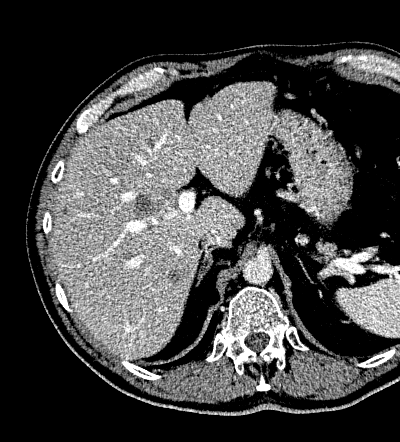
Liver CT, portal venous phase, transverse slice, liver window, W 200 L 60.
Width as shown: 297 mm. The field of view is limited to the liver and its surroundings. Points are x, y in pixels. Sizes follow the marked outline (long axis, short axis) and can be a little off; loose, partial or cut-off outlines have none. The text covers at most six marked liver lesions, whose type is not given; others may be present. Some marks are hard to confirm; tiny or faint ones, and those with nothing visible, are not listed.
This slice shows at least three marked liver lesions. (1) Hypoattenuating mass lesion, mostly in the right hepatic lobe, at (145, 206). (2) Round hypoattenuating, poorly enhancing focal lesion in the right liver lobe, at (175, 276). It is larger on the slices above. (3) 0.4 cm hypoattenuating focal lesion in the right lobe, at (65, 211). Lesion 3 is too small to characterize. Lesion 1's attenuation is about 60 HU; the adjacent liver is about 90 HU.